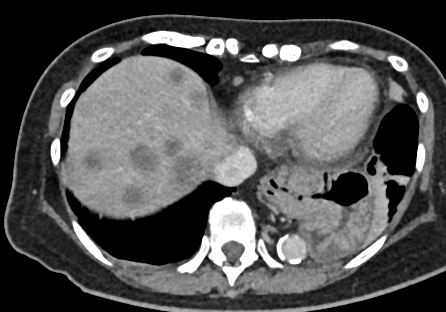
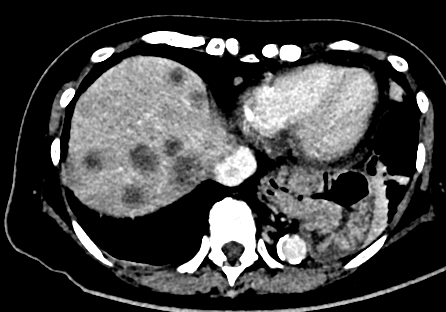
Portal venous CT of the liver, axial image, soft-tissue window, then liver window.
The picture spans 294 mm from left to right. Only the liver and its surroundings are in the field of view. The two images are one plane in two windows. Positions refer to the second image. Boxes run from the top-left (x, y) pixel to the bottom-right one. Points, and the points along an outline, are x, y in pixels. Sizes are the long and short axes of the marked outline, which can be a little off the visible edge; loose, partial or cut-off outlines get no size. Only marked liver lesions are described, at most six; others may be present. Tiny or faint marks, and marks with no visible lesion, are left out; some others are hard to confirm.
FINDINGS: At least seven marked liver lesions are seen on this slice. (1) Hypoattenuating, poorly enhancing mass lesion, 36 x 26 mm, in the liver, outline 171,137 175,137 180,140 182,144 182,151 184,153 196,154 205,166 204,174 201,179 188,188 176,188 169,182 170,159 163,151 163,144. (2) Hypoattenuating lesion in the right liver lobe, at (131, 196). It is larger on the slices below. (3) Poorly enhancing, hypoattenuating focal lesion, 23 x 19 mm, in the right lobe, outline 139,144 152,148 159,155 159,167 151,174 141,174 129,163 130,150. (4) Hypoattenuating, poorly enhancing lesion, 16 x 15 mm, in the right lobe, outline 91,149 99,151 103,157 102,168 94,172 87,170 82,164 84,154. (5) Round hypoattenuating lesion, 13 x 12 mm, in the liver, outline 175,67 179,67 184,71 184,79 179,84 172,84 167,79 168,71. (6) 10 x 9 mm poorly enhancing, hypoattenuating focal lesion in the liver, outline 197,91 201,92 204,96 201,104 198,106 194,105 191,100 191,94. Lesion 1 is hypoattenuating to the liver parenchyma by about 50 HU (45 versus 95 HU).
IMPRESSION: Multiple liver lesions. All are hypoattenuating to the liver.